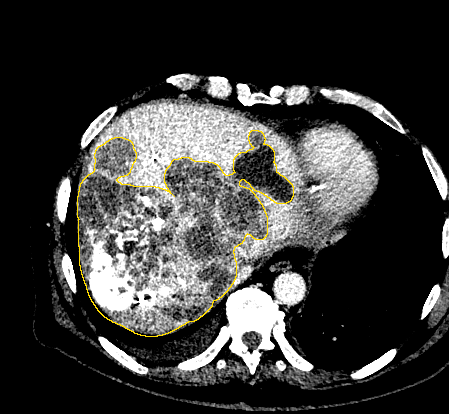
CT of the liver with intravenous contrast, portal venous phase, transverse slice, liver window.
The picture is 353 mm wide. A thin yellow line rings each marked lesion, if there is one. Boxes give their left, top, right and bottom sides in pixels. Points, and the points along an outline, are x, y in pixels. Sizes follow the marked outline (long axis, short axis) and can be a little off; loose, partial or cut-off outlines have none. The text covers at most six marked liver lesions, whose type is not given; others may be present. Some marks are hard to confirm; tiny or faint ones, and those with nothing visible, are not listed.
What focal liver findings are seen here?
There is a lobulated heterogeneous lesion in the liver, abutting the liver capsule, measuring about 189 by 142 mm overall.
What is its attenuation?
It could be a cluster of lesions or two adjacent lesions that have merged. A markedly hyperattenuating focus of over 500 HU lies within it at (100, 287).